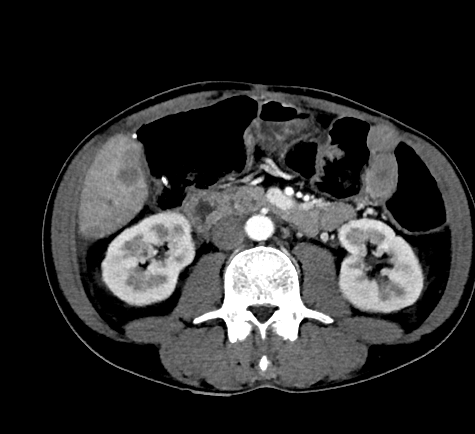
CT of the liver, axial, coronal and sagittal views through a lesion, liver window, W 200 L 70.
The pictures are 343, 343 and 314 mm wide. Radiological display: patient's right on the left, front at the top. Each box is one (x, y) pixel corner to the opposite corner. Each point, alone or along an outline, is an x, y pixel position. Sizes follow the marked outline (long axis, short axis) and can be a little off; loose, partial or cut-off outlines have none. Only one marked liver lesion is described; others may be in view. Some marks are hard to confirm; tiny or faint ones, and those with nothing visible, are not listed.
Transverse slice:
There is a hypoattenuating focal lesion in the right hepatic lobe, measuring about 1.7 x 1.4 cm. Its attenuation is about 55 HU; the adjacent liver is about 80 HU. Location on the image: (118, 167) to (140, 185).
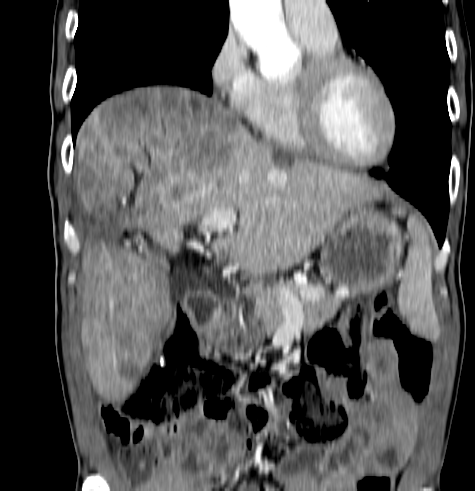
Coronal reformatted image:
Position: (129, 367).
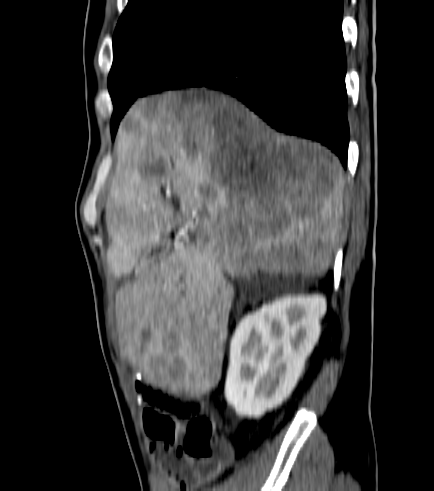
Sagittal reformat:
3.6 x 1.4 cm overall. Position: (164, 332) to (185, 380).
IMPRESSION: Hypoattenuating focal lesion in the right hepatic lobe.